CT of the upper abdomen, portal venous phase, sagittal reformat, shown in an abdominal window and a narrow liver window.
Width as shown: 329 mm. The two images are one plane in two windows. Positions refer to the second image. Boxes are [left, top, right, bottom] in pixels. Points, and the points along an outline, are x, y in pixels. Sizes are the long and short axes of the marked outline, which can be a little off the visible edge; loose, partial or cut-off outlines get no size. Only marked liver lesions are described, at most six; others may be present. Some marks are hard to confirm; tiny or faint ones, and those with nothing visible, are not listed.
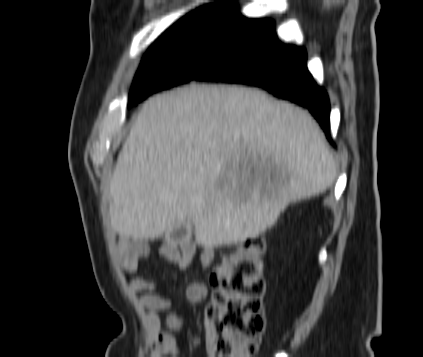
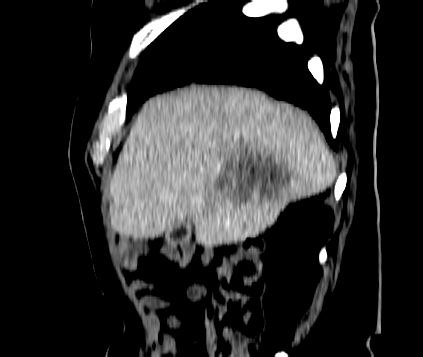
Poorly enhancing, hypoattenuating lesion in the right hepatic lobe, about 65 by 48 mm. Its attenuation is about 55 HU; the adjacent liver is about 90 HU. Its bounding box is [208, 142, 290, 205].